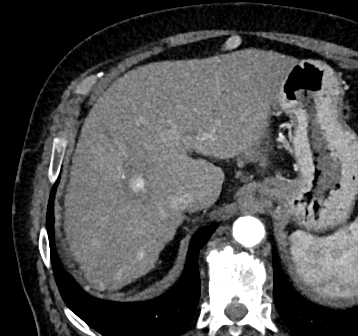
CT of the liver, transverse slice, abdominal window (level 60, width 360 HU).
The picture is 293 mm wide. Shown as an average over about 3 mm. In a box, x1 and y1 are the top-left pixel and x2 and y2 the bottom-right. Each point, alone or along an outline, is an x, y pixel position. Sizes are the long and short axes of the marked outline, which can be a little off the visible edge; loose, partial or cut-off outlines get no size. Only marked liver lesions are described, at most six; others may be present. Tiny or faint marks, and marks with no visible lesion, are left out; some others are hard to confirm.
- Findings: There is a heterogeneous focal lesion in the right hepatic lobe.
- Appearance: It is heterogeneous, ranging from about 35 to 155 HU.
- Position: (136, 185).
- Impression: Heterogeneous focal lesion in the right hepatic lobe.